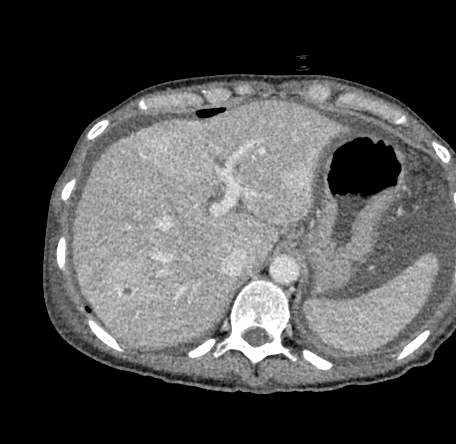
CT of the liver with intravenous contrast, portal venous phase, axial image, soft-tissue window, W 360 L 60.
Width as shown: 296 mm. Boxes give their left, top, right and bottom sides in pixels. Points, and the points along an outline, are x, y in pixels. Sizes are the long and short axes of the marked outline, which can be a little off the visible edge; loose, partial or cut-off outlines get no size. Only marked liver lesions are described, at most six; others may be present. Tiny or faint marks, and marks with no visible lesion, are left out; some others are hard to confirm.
On this image: This slice shows a hypoattenuating focal lesion in the right hepatic lobe, toward the back. This slice passes near its upper end. Position: (126, 291).
IMPRESSION: Hypoattenuating focal lesion in the right hepatic lobe.